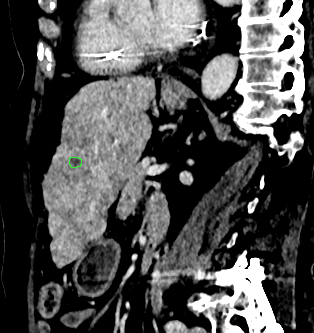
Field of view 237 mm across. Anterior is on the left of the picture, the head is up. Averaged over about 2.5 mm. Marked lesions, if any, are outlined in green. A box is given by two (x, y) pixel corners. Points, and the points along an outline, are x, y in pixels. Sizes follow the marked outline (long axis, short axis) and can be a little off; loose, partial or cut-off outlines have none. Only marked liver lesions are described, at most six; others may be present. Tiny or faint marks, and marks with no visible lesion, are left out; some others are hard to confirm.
Abdominal CT, portal venous phase, sagittal reconstruction, liver window.
Findings: This plane shows a hypoattenuating lesion in the left liver lobe, about 9 x 7 mm.
Conclusion: Hypoattenuating lesion in the left liver lobe, 9 mm on this plane.